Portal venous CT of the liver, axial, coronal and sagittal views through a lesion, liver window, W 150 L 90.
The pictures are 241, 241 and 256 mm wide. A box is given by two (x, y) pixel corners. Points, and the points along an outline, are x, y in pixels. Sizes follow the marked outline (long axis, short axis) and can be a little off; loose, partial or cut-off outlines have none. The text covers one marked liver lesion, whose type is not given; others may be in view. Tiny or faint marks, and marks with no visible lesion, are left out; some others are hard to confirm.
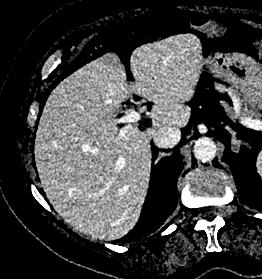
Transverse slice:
Hypoattenuating lesion in the right hepatic lobe, about 15 by 11 mm. It is well defined. Its bounding box is (138, 118)-(151, 130).
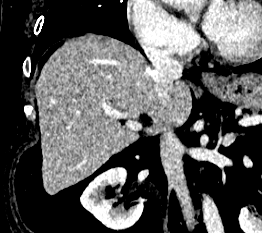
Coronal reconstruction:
15 by 11 mm. Position: (138, 113)-(151, 126).
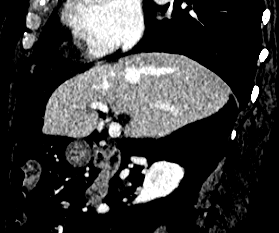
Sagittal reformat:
13 by 12 mm. Its bounding box is (118, 113)-(130, 126).
Summary: The lesion has a longest axial diameter of 15 mm over all slices, spans 13 mm from top to bottom and holds about 1.1 mL.